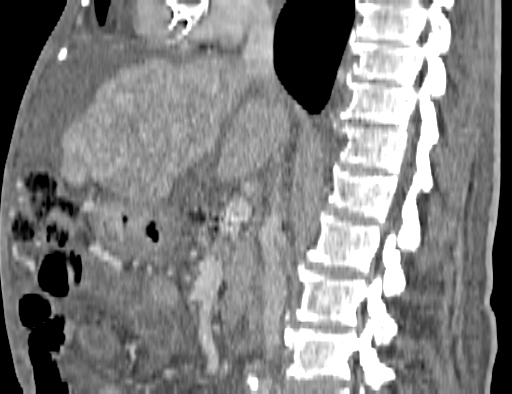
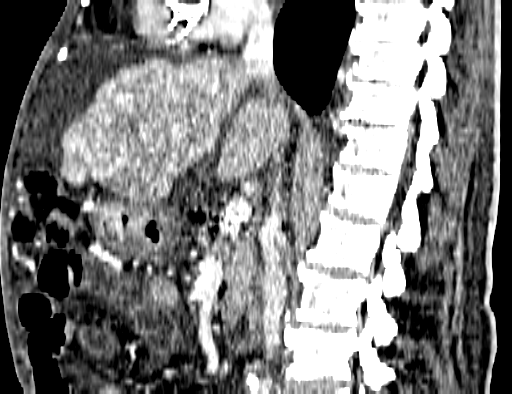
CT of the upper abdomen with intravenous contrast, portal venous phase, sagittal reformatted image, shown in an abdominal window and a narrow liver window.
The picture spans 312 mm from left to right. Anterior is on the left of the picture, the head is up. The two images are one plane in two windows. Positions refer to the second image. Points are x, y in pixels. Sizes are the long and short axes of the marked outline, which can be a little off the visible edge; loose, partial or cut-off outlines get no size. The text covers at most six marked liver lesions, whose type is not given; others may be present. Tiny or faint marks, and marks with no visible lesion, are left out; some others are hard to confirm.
Description: A large lobulated lesion with heterogeneous contrast enhancement is seen in the left liver lobe. Its values run from about 55 to 110 HU. It may consist of adjoining lesions. Location on the image: (166, 95).
Summary: Large lobulated lesion with heterogeneous contrast enhancement in the left liver lobe on this plane.